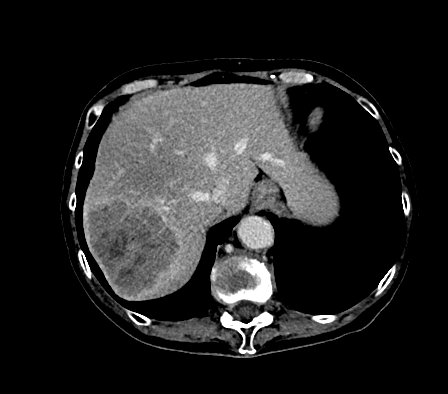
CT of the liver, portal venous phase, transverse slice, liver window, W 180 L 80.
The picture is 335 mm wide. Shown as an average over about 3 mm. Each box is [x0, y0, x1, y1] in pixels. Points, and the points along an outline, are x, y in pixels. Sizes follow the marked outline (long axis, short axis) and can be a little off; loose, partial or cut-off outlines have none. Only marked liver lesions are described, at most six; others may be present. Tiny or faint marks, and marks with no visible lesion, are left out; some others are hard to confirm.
FINDINGS: This slice shows a hypoattenuating mass in the right liver lobe, about 74 by 58 mm. It measures about 60 HU against about 90 HU in the liver around it. Its outline runs through 115,202 123,203 130,209 143,207 150,209 157,214 172,231 177,244 176,251 169,265 156,276 151,286 138,294 126,293 109,276 105,268 105,263 93,243 88,227 87,213 90,209.
Impression: Hypoattenuating mass in the right liver lobe, 7.4 cm on this slice.